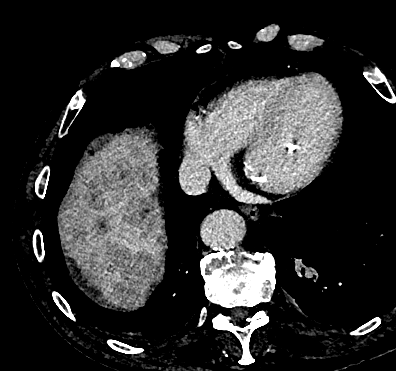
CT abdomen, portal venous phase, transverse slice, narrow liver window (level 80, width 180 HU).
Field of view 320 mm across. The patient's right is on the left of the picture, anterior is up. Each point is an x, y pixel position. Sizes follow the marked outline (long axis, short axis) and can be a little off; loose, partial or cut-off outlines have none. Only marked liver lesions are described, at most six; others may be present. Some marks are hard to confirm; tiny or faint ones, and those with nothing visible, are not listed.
There are six marked areas on this slice; they are parts of three liver lesions. (1a) Hypoattenuating part in the right lobe, posteriorly, at (142, 264). This slice passes near its upper end. (1b) Lobulated hypoattenuating part, in the right hepatic lobe, at (144, 209). It is larger on the slices below. (1c) Slightly hypoattenuating part, in the right hepatic lobe, at (95, 198). This slice passes near its upper end. (2) Oval poorly enhancing, hypoattenuating lesion, 16 x 12 mm, in the right hepatic lobe, at (101, 226). (1d) Slightly hypoattenuating part in the right hepatic lobe, posteriorly, at (125, 293). It is larger on the slices below. (3) 6 mm hypoattenuating lesion in the right liver lobe, at (123, 174). Lesion 3 is too small to characterize. Part 1a's attenuation is about 70 HU; the adjacent liver is about 90 HU. Its outline is notched, as when neighboring lesions touch.